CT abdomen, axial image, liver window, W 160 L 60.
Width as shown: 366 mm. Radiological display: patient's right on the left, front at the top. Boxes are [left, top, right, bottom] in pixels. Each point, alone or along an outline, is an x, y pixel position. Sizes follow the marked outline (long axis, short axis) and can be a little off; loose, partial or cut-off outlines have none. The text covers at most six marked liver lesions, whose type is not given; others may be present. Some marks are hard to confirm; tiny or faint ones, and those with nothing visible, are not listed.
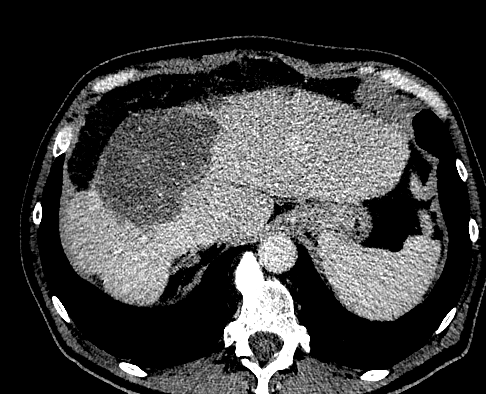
{"findings": "There are three marked areas on this slice; they are parts of two liver lesions. (1a) 106 x 78 mm ovoid hypoattenuating part mainly in the right lobe, subcapsular, outline 173,110 198,115 206,114 217,122 219,130 210,142 206,170 199,181 182,193 180,211 172,220 159,221 144,227 128,220 119,221 104,206 95,189 96,172 101,157 121,124 131,115 139,111. (2) Hypoattenuating focal lesion, in the left hepatic lobe, subcapsular, at (287, 92). (1b) Hypoattenuating part in the left hepatic lobe, at (214, 103).", "appearance": "Part 1a measures about 35 HU against about 80 HU in the liver around it.", "impression": "Multiple liver lesions in both lobes, up to 10.6 cm here. All are hypoattenuating to the liver."}